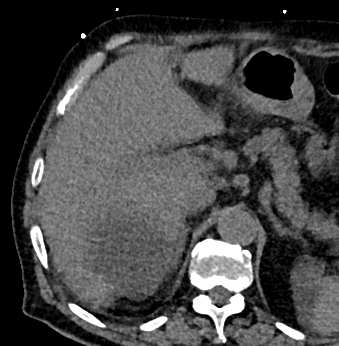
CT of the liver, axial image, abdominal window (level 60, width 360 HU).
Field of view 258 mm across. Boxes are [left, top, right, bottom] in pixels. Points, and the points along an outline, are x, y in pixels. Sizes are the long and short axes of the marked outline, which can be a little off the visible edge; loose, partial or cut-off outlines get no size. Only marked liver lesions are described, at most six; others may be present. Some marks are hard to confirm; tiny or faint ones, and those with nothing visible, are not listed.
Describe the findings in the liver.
There is a round lesion in the right hepatic lobe, measuring about 6.7 x 6.7 cm.
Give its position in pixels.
Its bounding box is [84, 206, 168, 291].